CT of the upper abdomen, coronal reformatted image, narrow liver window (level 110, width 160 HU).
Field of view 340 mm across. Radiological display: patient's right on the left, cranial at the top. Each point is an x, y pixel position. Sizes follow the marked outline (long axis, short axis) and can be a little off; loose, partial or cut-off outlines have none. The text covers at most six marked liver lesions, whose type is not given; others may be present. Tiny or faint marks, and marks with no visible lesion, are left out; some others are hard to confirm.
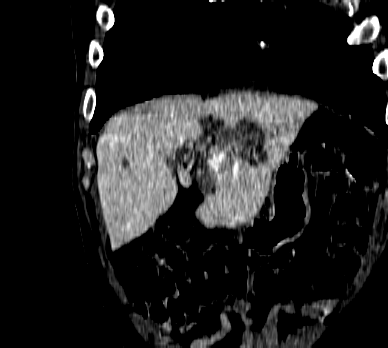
Two focal liver lesions are marked on this plane. (1) Large hypoattenuating mass, mostly in the left hepatic lobe, at (245, 141). (2) Hypoattenuating lesion, 0.8 x 0.6 cm, in the right hepatic lobe, at (124, 162). Lesion 2 is too small to characterize. Lesion 1 is hypoattenuating to the liver parenchyma by about 55 HU (70 versus 125 HU). Its attenuation is heterogeneous, from about 40 to 100 HU. It could be a cluster of lesions or two adjacent lesions that have merged. Its margin is well defined.